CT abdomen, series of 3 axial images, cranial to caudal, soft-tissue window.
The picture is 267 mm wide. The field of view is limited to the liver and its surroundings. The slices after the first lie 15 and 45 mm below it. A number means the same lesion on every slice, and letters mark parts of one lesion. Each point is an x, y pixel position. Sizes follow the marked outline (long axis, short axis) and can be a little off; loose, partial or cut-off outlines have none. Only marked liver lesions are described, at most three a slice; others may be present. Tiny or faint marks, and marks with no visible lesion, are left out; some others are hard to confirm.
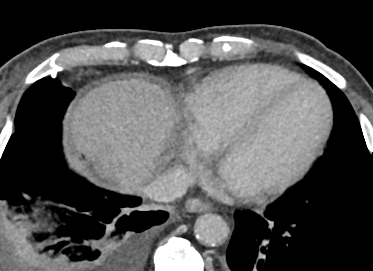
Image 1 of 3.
No liver lesion is outlined on this slice.
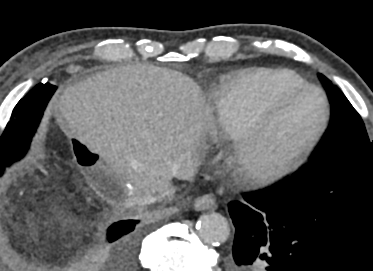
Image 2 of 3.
No focal liver lesion is marked on this slice.
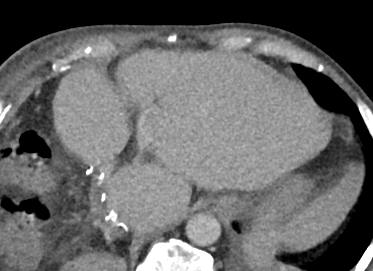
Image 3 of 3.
No focal liver lesion is marked on this slice.
Impression: No focal liver lesion is marked in this scan.